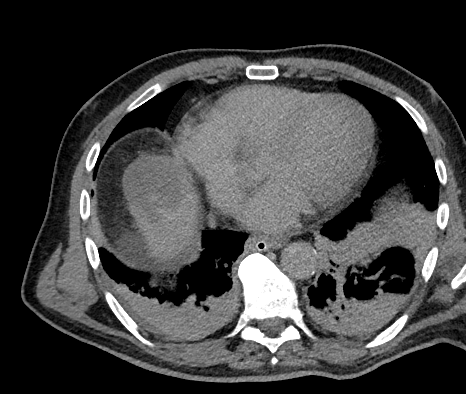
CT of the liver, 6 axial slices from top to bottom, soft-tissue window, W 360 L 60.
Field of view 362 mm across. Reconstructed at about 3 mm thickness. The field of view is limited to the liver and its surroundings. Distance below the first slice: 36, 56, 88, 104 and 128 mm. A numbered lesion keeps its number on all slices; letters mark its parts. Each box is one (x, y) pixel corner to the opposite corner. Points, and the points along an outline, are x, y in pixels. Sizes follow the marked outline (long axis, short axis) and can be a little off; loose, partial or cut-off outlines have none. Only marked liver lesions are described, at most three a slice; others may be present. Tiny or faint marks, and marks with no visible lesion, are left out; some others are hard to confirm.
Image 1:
(1) There is a hypoattenuating lesion mostly in the right hepatic lobe, abutting the liver capsule. It is hypoattenuating to the liver parenchyma by about 25 HU (45 versus 70 HU). Position: (151, 185).
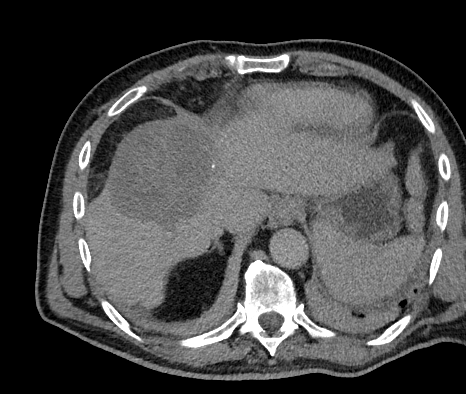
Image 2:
(1) There is a round hypoattenuating lesion mostly in the right hepatic lobe, measuring about 94 x 80 mm. Its attenuation is about 40 HU; the adjacent liver is about 70 HU. Position: (107, 121) to (219, 227).
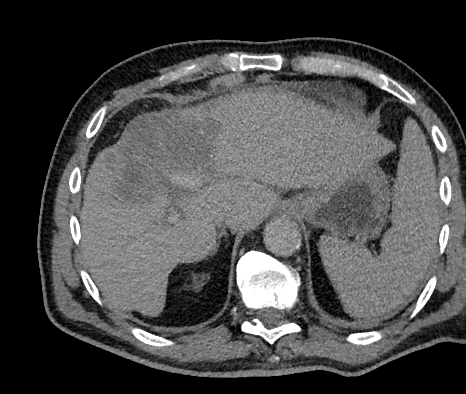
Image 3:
(1) A hypoattenuating mass lesion is seen mainly in the right lobe; it measures about 106 x 67 mm overall on this slice. It is hypoattenuating to the liver parenchyma by about 25 HU (45 versus 70 HU). It could be a cluster of lesions or two adjacent lesions that have merged. Its bounding box is (104, 103) to (220, 205).
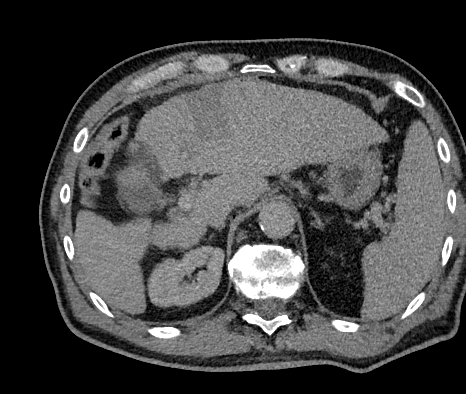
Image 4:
(1) Hypoattenuating mass in the liver, about 45 x 34 mm. It is hypoattenuating to the liver parenchyma by about 20 HU (50 versus 70 HU). Its bounding box is (186, 85) to (228, 139).
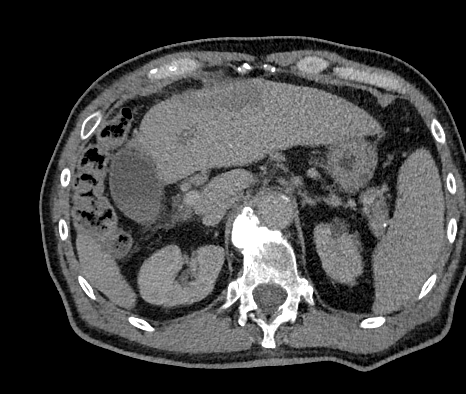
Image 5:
One marked liver lesion appears as two separate parts on this slice. (1a) Large hypoattenuating part mostly in the left hepatic lobe, abutting the liver capsule, at (222, 93). It is larger on the slices above. (1b) Ovoid hypoattenuating part, in the liver, at (186, 136). It is larger on the slices above. Part 1a is hypoattenuating to the liver parenchyma by about 20 HU (50 versus 70 HU).
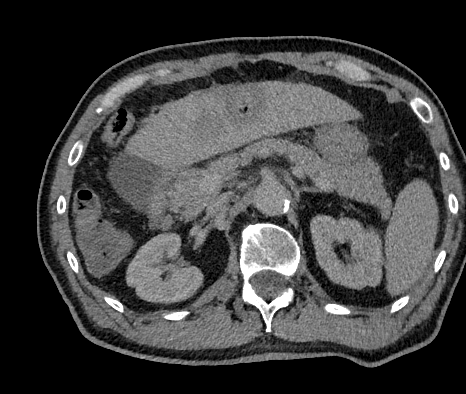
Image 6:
(1) Large hypoattenuating lesion mainly in the left lobe, subcapsular. This slice passes near its lower end. Its attenuation is about 50 HU; the adjacent liver is about 75 HU. It may consist of adjoining lesions. It lies at (242, 103).
IMPRESSION: Marked liver lesions in both lobes; areas that are separate on one slice join above or below it.